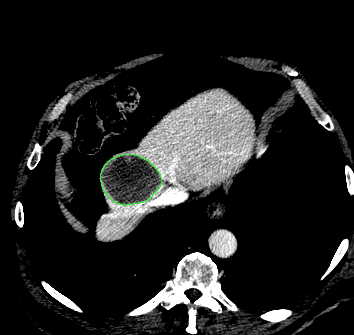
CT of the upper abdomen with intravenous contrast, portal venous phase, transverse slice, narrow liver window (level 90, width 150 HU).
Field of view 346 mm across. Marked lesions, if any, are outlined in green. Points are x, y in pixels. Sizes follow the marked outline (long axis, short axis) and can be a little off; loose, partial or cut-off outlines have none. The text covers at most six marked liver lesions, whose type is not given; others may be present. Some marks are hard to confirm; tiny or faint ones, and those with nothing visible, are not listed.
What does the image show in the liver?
A poorly enhancing, hypoattenuating mass lesion is seen in the liver; it measures about 59 by 48 mm on this slice.
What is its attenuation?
Its attenuation is about 45 HU; the adjacent liver is about 125 HU.